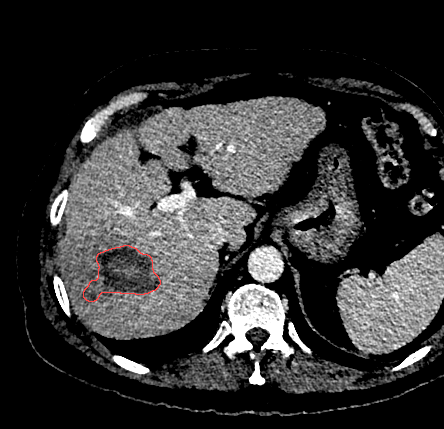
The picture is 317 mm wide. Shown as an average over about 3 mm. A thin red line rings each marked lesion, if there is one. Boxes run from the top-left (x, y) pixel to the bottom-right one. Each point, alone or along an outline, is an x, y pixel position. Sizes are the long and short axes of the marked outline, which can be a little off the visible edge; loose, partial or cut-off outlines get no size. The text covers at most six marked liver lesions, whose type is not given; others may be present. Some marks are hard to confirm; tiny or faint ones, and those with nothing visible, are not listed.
Portal venous liver CT, axial image, narrow liver window (level 80, width 160 HU).
{"findings": "There is a lobulated poorly enhancing, hypoattenuating mass lesion in the right hepatic lobe, posteriorly, measuring about 55 by 35 mm overall.", "appearance": "It measures about 40 HU against about 80 HU in the liver around it. Its outline is notched, as when neighboring lesions touch.", "impression": "Lobulated poorly enhancing, hypoattenuating mass lesion, 5.5 cm, in the right hepatic lobe."}